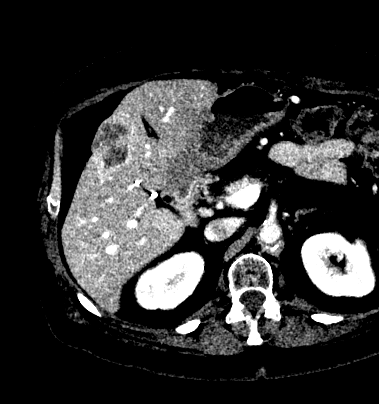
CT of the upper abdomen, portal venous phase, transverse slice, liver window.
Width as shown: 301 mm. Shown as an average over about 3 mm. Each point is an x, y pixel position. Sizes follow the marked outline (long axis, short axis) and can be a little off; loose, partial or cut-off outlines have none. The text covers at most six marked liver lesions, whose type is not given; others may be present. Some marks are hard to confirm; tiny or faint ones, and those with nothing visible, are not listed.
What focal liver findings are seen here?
A hypoattenuating lesion is seen in the right hepatic lobe, toward the front, subcapsular; it measures about 35 x 26 mm on this slice.
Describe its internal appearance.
Its attenuation is about 60 HU; the adjacent liver is about 110 HU. It enhances only in part, measuring from about 35 to 105 HU.